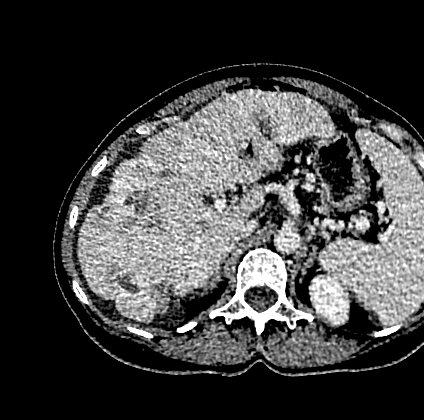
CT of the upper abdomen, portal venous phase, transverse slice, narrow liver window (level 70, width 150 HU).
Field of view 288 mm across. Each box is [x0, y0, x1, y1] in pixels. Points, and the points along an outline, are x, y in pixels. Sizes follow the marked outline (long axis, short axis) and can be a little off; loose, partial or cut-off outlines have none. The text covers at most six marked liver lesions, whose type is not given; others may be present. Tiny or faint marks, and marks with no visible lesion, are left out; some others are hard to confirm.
- Findings: At least four marked liver lesions are seen on this slice. (1) Hypoattenuating lesion, in the right liver lobe, at (144, 211). (2) 18 x 10 mm ovoid poorly enhancing, hypoattenuating lesion in the right lobe, within [115, 274, 137, 291]. (3) Hypoattenuating lesion in the right liver lobe, at (163, 290). (4) Hypoattenuating lesion, in the left lobe, at (260, 125). This slice passes near its lower end.
- Appearance: Lesion 1 is hypoattenuating to the liver parenchyma by about 25 HU (75 versus 100 HU). It enhances unevenly, from about 40 to 110 HU.
- Impression: Multiple liver lesions in both lobes. All are hypoattenuating to the liver.